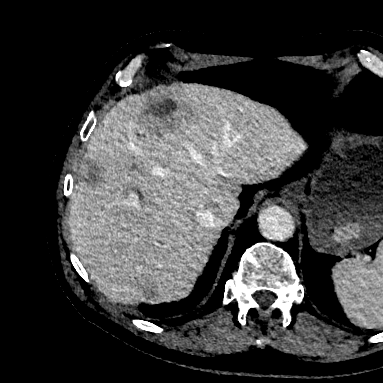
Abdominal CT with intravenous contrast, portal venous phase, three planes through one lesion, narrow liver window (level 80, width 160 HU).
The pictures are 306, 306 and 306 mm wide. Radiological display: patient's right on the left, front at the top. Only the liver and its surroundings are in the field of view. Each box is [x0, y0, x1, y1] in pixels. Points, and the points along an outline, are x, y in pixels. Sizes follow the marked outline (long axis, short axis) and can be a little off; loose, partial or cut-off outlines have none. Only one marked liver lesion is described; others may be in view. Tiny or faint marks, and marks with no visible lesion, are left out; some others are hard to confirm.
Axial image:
There is a hypoattenuating lesion in the right hepatic lobe, measuring about 2.3 x 1.9 cm. It measures about 70 HU against about 95 HU in the liver around it. Its bounding box is [81, 160, 104, 188].
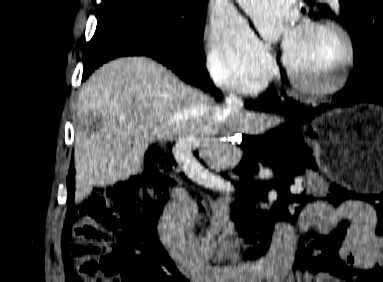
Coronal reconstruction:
2.2 x 1.9 cm. It lies within [81, 110, 103, 134].
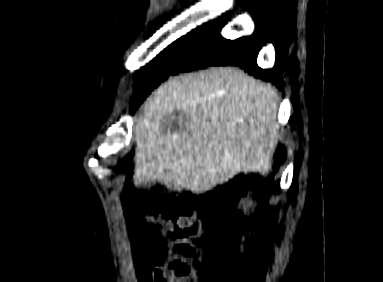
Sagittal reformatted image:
2.6 x 2.2 cm. Location on the image: [160, 110, 189, 134].
Conclusion: Hypoattenuating lesion in the right hepatic lobe.